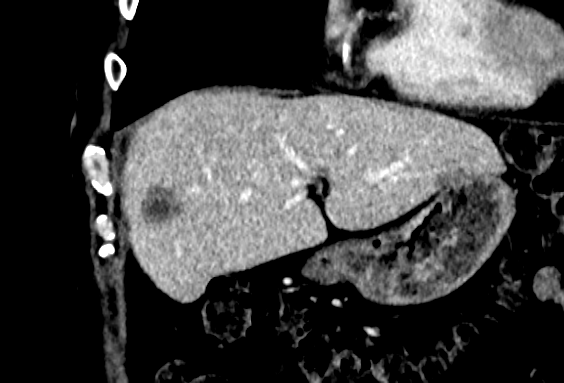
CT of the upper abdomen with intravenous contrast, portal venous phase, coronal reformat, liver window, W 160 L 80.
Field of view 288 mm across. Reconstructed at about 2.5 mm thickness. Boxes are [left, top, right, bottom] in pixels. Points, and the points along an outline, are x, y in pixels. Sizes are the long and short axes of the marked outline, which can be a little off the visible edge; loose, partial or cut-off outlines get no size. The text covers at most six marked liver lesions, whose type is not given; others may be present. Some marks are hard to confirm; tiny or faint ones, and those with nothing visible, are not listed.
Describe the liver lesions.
This plane shows two marked liver lesions. (1) Poorly enhancing, hypoattenuating focal lesion, 22 x 21 mm, in the right liver lobe, within [142, 186, 182, 226]. (2) Hypoattenuating lesion, in the left lobe, at (447, 179).
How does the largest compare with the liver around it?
Lesion 1's attenuation is about 60 HU; the adjacent liver is about 105 HU.